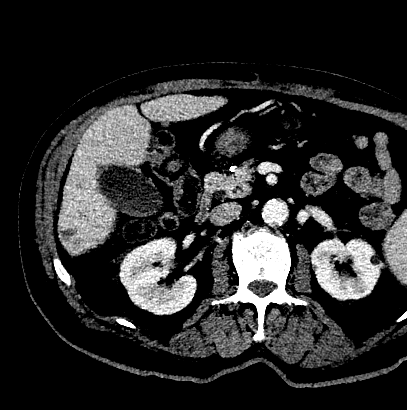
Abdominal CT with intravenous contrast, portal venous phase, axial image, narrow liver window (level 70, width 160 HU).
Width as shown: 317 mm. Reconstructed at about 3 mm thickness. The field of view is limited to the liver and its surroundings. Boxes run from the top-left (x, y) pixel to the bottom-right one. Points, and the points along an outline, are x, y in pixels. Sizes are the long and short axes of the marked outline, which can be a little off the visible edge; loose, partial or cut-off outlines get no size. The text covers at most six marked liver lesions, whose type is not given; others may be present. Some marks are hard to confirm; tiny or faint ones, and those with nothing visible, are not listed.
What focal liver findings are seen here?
A hypoattenuating, poorly enhancing lesion is seen in the right liver lobe. This slice passes near its lower end.
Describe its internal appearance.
It measures about 50 HU against about 95 HU in the liver around it.
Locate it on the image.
Position: (67, 235).